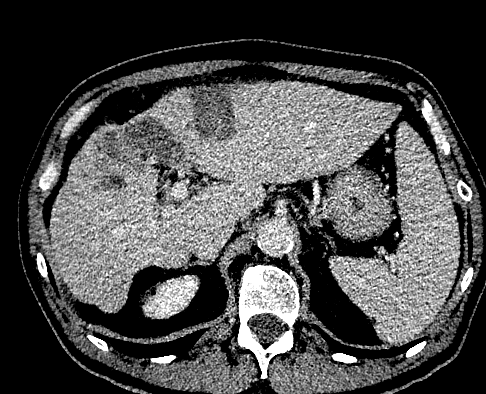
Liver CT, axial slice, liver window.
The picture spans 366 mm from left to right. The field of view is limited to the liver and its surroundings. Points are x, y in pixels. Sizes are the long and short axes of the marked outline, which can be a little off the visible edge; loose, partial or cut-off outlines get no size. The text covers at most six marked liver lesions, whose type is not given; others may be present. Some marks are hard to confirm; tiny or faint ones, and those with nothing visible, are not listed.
{"findings": "One marked liver lesion appears as two separate parts on this slice. (1a) Large lobulated hypoattenuating part, mainly in the right lobe, at (124, 150). (1b) Ovoid hypoattenuating part, 45 x 34 mm, mostly in the left hepatic lobe, at (213, 116).", "appearance": "Part 1a's attenuation is about 45 HU; the adjacent liver is about 75 HU. It could be a cluster of lesions or two adjacent lesions that have merged."}